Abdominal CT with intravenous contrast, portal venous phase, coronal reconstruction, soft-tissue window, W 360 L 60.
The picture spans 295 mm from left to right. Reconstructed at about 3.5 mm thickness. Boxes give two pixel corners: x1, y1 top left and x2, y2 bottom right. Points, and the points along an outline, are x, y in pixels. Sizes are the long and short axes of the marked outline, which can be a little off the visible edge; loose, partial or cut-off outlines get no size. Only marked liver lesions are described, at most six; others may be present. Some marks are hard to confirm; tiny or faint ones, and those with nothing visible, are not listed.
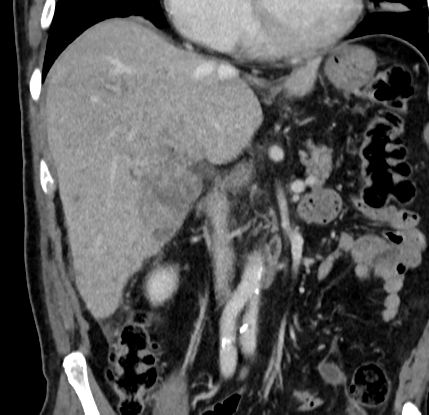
On this image: This plane shows two marked liver lesions. (1) Hypoattenuating lesion, 82 x 43 mm, mainly in the right lobe, outline 178,124 182,125 186,134 186,146 189,154 186,169 198,180 199,191 185,213 176,221 168,238 157,240 151,235 152,227 145,222 139,208 139,175 147,166 147,159 143,155 143,150 148,145 156,143 164,129. (2) Hypoattenuating lesion, 4 mm, in the right hepatic lobe, outline 75,196 78,196 78,200 74,200. At this size, lesion 2 is too small to characterize. Lesion 1 measures about 65 HU against about 95 HU in the liver around it. It shows heterogeneous contrast enhancement, from about 40 to 90 HU.
Impression: Multiple liver lesions in the right lobe, up to 8.2 cm here.